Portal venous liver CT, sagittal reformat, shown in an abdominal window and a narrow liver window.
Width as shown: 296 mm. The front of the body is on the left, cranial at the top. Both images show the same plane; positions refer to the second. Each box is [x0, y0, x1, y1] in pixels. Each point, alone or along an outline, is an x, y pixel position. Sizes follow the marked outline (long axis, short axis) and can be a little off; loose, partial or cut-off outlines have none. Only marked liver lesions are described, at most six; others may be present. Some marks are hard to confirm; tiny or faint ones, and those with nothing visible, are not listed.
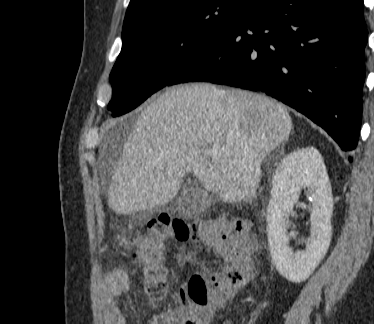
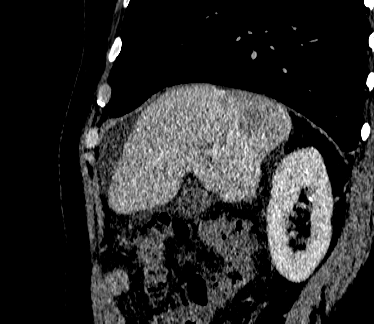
FINDINGS: This plane shows a large mildly hypoattenuating mass lesion in the right liver lobe, subcapsular. It is hypoattenuating to the liver parenchyma by about 15 HU (70 versus 85 HU). It lies at (254, 118).
Impression: Large mildly hypoattenuating mass lesion in the right liver lobe.